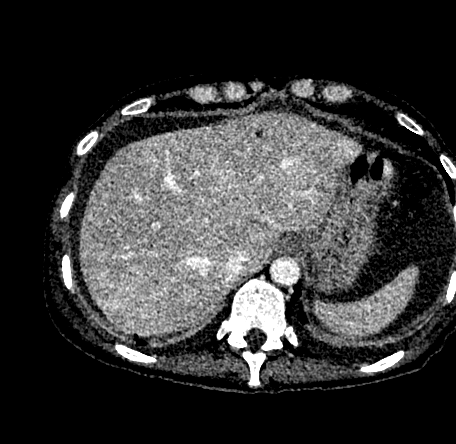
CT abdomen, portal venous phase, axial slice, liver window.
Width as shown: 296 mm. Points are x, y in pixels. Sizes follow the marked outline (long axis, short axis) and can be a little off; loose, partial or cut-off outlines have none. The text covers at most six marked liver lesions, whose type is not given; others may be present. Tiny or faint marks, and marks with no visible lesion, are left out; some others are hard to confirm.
On this image: Hypoattenuating focal lesion in the left hepatic lobe, about 0.5 cm. It is too small to characterize. Location on the image: (258, 133).
Impression: Hypoattenuating focal lesion in the left hepatic lobe, 5 mm on this slice.